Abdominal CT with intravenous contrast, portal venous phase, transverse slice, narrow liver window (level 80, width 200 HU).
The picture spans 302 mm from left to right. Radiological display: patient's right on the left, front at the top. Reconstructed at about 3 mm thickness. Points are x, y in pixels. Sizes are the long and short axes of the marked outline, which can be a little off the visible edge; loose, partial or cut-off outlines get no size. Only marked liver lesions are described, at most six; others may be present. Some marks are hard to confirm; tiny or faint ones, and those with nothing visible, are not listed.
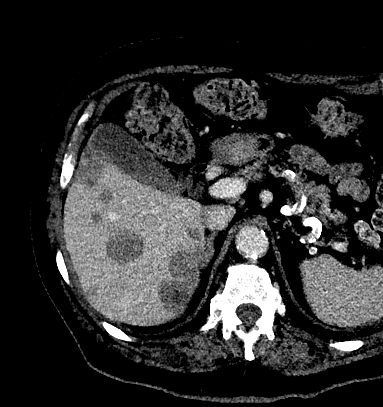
- Findings: This slice shows six marked areas, which belong to five liver lesions. (1a) Lobulated poorly enhancing, hypoattenuating part, 68 by 29 mm overall, mostly in the right hepatic lobe, abutting the liver capsule, at (185, 264). (1b) Round poorly enhancing, hypoattenuating part, 31 by 29 mm, in the right lobe, at (125, 244). (2) Hypoattenuating, poorly enhancing mass lesion, in the right lobe, at (89, 172). (3) 9 mm hypoattenuating lesion in the right lobe, at (105, 195). (4) Hypoattenuating focal lesion, 8 mm, in the right lobe, at (96, 217). (5) Hypoattenuating focal lesion in the right hepatic lobe, toward the back, at (92, 291). This slice passes near its upper end. Lesion 4 is too small to characterize.
- Appearance: Part 1a is hypoattenuating to the liver parenchyma by about 40 HU (55 versus 95 HU). It may consist of adjoining lesions.
- Impression: Multiple liver lesions in the right lobe, up to 6.8 cm here. All are hypoattenuating to the liver.